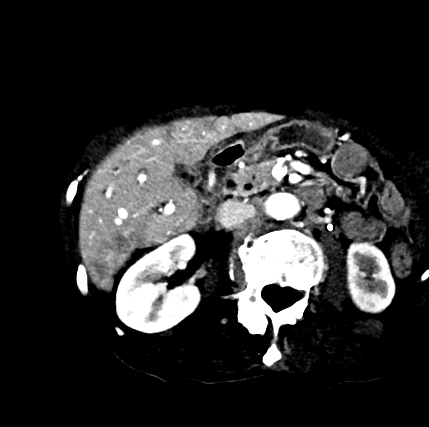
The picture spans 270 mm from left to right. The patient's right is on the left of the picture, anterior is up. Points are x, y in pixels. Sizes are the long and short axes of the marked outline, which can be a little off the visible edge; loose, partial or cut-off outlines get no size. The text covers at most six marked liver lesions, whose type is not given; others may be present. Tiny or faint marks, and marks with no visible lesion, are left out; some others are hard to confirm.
Liver CT, transverse slice, liver window, W 150 L 120.
On this image: This slice shows two marked liver lesions. (1) Hypoattenuating lesion, 1.0 x 0.9 cm, in the right lobe, at (120, 244). (2) Hypoattenuating focal lesion, 1.0 x 0.8 cm, in the right hepatic lobe, toward the back, at (100, 267). Lesion 1's attenuation is about 105 HU; the adjacent liver is about 130 HU.
Impression: Two liver lesions in the right lobe, the largest 1.0 cm on this slice.